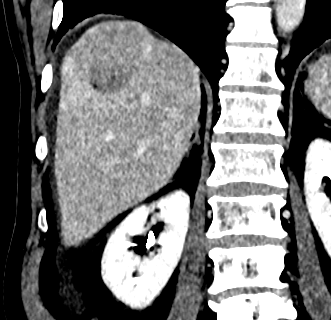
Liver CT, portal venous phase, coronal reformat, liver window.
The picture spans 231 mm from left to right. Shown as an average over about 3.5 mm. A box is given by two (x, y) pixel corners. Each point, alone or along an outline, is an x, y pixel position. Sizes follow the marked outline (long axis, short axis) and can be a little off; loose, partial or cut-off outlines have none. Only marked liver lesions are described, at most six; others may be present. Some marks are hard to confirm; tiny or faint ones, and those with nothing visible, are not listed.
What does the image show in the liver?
Faintly hypoattenuating mass in the right hepatic lobe, about 57 by 46 mm.
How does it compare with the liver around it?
It measures about 90 HU against about 105 HU in the liver around it.
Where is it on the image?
Location on the image: (74, 21)-(150, 92).